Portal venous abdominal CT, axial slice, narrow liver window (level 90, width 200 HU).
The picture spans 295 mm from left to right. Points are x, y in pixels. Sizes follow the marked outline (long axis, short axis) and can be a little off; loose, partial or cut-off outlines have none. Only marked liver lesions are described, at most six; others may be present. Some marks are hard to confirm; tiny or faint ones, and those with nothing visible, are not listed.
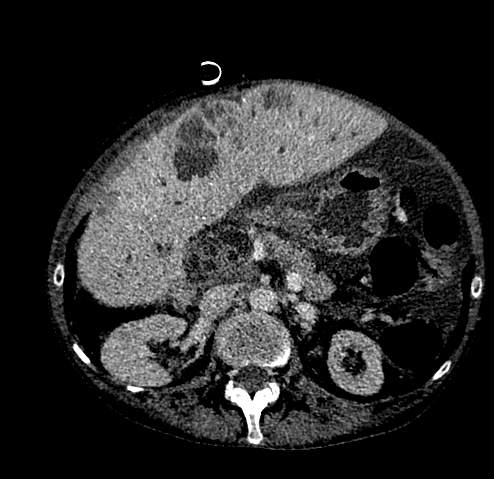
Findings: Three focal liver lesions are marked on this slice. (1) 5.3 x 3.4 cm hypoattenuating lesion mainly in the left lobe, at (195, 147). (2) 2.0 x 1.3 cm ovoid hypoattenuating lesion in the left liver lobe, at (270, 99). (3) Hypoattenuating lesion in the right liver lobe, at (110, 198). Lesion 1's attenuation is about 55 HU; the adjacent liver is about 105 HU. It enhances only in part, measuring from about 25 to 100 HU.
Summary: Multiple liver lesions in both lobes, up to 5.3 cm here. All are hypoattenuating to the liver.